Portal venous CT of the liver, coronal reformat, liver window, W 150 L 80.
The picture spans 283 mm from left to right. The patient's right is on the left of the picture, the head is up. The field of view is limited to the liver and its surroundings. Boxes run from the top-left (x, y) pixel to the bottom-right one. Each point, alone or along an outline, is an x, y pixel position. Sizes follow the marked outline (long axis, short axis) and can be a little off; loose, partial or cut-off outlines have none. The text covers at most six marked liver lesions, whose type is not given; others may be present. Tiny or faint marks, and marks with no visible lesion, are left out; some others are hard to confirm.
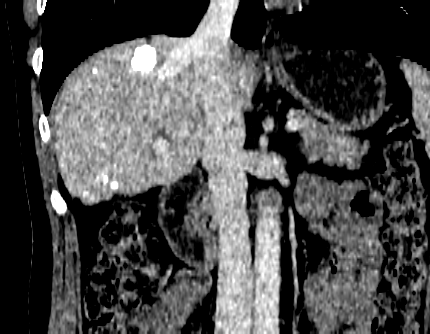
On this image: There is a markedly hyperattenuating focal lesion in the right liver lobe, measuring about 18 x 16 mm. It contains markedly hyperattenuating material (over 500 HU) at (140, 53). Position: (133, 49) to (154, 72).
Impression: Markedly hyperattenuating focal lesion, 1.8 cm, in the right liver lobe.